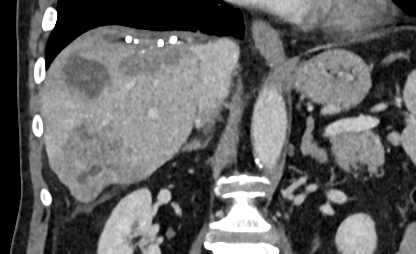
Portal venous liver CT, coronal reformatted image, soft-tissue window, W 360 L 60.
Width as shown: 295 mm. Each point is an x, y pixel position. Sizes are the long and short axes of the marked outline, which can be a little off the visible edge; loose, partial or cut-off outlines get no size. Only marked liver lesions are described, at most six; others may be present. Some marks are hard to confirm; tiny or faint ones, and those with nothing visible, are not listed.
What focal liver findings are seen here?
This plane shows three marked areas, which belong to two liver lesions. (1) 6.7 x 5.3 cm hypoattenuating lesion in the right hepatic lobe, at (91, 158). (2a) Large hypoattenuating part in the right hepatic lobe, abutting the liver capsule, at (144, 56). (2b) Hypoattenuating part, 3.7 x 3.1 cm, in the right hepatic lobe, at (83, 75).
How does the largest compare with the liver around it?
Lesion 1's attenuation is about 75 HU; the adjacent liver is about 110 HU. It enhances unevenly, from about 40 to 100 HU.